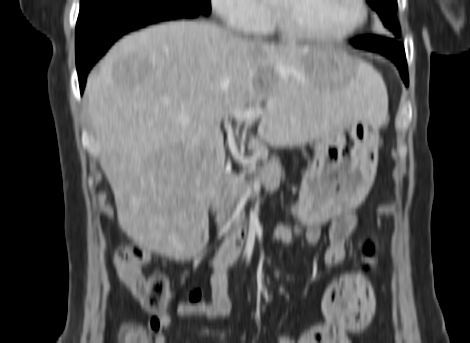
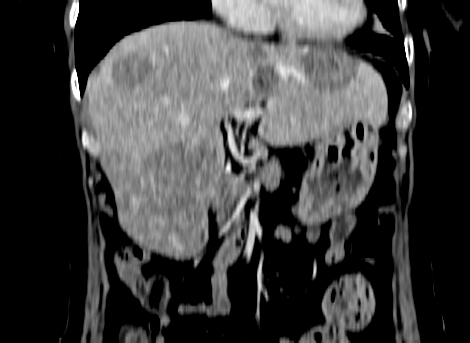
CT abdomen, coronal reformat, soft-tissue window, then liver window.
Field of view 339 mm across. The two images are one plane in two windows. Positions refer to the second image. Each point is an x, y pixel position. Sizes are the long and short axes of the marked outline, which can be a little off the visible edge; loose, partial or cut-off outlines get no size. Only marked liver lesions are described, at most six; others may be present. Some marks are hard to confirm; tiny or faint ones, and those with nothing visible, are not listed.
There are five marked areas on this plane; they are parts of four liver lesions. (1a) Large slightly hypoattenuating part, in the liver, subcapsular, at (162, 200). (2) 42 by 35 mm hypoattenuating lesion in the left liver lobe, at (327, 65). (3) Hypoattenuating lesion, 32 by 26 mm, in the liver, at (128, 72). (4) Hypoattenuating lesion in the left hepatic lobe, at (265, 78). This plane passes near its edge. (1b) Slightly hypoattenuating part in the right liver lobe, at (109, 159). Part 1a measures about 80 HU against about 95 HU in the liver around it.